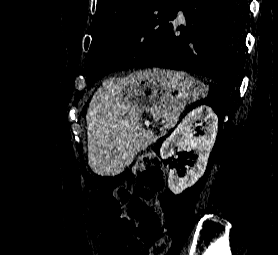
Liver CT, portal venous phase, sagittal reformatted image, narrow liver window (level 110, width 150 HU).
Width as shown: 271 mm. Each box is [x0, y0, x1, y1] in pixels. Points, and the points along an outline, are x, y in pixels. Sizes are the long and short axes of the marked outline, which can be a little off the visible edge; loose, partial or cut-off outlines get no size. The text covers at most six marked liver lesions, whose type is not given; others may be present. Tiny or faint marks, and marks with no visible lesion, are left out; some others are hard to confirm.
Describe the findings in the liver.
This plane shows a hypoattenuating focal lesion in the right liver lobe.
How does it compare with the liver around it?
Its attenuation is about 75 HU; the adjacent liver is about 100 HU.
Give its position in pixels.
Position: (147, 95).